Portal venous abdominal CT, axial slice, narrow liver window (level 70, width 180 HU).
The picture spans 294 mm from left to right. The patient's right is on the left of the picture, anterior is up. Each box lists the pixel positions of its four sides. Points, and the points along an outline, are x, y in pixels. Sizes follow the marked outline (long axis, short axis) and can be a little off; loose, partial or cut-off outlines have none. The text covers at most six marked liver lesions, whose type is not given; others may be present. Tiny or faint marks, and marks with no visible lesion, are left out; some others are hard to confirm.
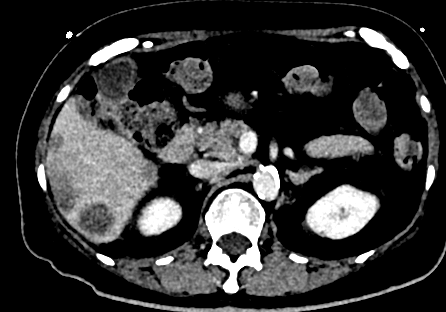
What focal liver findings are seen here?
There are four marked areas on this slice; they are parts of three liver lesions. (1a) 25 x 22 mm rounded hypoattenuating part in the right liver lobe, toward the back, outline (96, 203) (106, 205) (114, 219) (111, 228) (103, 235) (89, 235) (81, 230) (77, 224) (79, 210). (1b) 30 x 15 mm poorly enhancing, hypoattenuating part in the right lobe, outline (52, 171) (64, 173) (71, 179) (76, 193) (75, 209) (69, 212) (63, 212) (59, 209) (50, 175). (2) Poorly enhancing, hypoattenuating focal lesion, 10 x 8 mm, in the right liver lobe, outline (147, 166) (151, 167) (154, 172) (154, 177) (150, 180) (146, 179) (143, 175) (143, 170). (3) 9 mm hypoattenuating focal lesion in the right liver lobe, outline (54, 136) (61, 139) (61, 144) (56, 148) (53, 148) (50, 145) (50, 141). Lesion 3 is too small to characterize.
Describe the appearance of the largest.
Part 1a is hypoattenuating to the liver parenchyma by about 55 HU (40 versus 95 HU). It is well defined.